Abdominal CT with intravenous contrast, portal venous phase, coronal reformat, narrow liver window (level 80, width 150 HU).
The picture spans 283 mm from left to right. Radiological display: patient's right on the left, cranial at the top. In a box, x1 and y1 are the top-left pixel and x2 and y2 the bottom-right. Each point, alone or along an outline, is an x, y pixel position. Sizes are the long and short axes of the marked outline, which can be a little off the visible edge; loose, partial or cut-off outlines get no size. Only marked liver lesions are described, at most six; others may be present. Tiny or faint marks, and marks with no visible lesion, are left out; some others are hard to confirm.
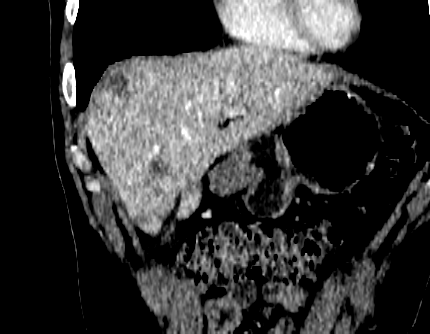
- Findings: This plane shows two marked liver lesions. (1) Hypoattenuating lesion, 22 by 18 mm, mostly in the right hepatic lobe, outline 111,70 115,70 116,73 122,73 122,75 127,79 129,91 127,99 117,99 116,96 110,96 109,93 104,93 102,90 105,76 107,73 110,73. (2) Hypoattenuating focal lesion, in the liver, at (158, 170).
- Appearance: Lesion 1's attenuation is about 60 HU; the adjacent liver is about 95 HU.
- Impression: Multiple liver lesions.